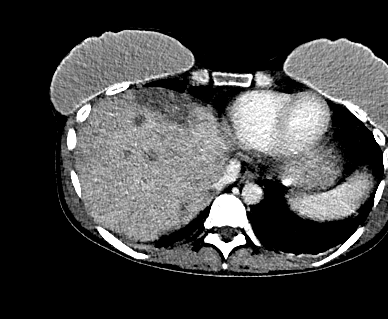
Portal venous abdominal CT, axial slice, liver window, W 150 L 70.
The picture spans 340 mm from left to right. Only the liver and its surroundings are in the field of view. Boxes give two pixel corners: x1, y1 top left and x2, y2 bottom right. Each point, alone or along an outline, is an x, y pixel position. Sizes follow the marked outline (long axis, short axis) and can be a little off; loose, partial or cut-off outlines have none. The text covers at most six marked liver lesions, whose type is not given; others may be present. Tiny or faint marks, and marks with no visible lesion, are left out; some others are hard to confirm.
On this image: There are four marked areas on this slice; they are parts of three liver lesions. (1a) Hypoattenuating, poorly enhancing part, in the liver, subcapsular, at (170, 106). This slice passes near its upper end. (1b) Poorly enhancing, hypoattenuating part, in the right hepatic lobe, at (139, 119). It is larger on the slices below. (2) Hypoattenuating lesion in the liver, at (183, 206). (3) Hypoattenuating lesion, in the right lobe, at (152, 156). This slice passes near its lower end. Part 1a is hypoattenuating to the liver parenchyma by about 35 HU (45 versus 80 HU).
IMPRESSION: Multiple liver lesions. All are hypoattenuating to the liver.